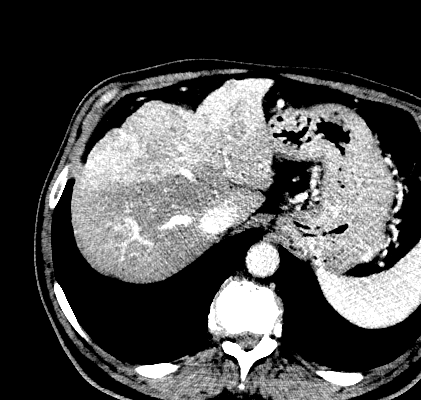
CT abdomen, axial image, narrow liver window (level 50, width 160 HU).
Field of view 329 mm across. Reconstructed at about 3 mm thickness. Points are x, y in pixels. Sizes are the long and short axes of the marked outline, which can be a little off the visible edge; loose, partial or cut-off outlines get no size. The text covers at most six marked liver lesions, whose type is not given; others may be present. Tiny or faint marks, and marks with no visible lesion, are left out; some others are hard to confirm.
One marked liver lesion appears as two separate parts on this slice. (1a) Large lobulated part, in the liver, at (159, 137). (1b) Part in the left liver lobe, at (236, 128). Part 1a's outline is notched, as when neighboring lesions touch.